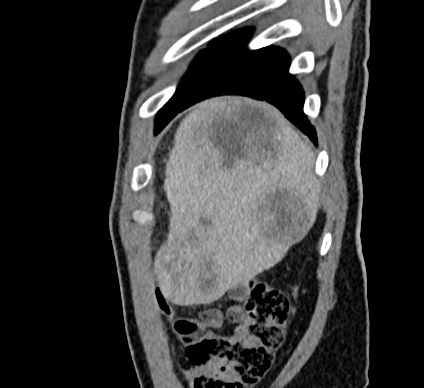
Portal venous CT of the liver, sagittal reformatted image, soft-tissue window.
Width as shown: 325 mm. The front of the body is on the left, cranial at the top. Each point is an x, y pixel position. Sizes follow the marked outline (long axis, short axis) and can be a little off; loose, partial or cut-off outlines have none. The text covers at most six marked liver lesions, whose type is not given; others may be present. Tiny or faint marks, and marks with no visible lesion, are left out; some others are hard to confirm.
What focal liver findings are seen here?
There are four marked areas on this plane; they are parts of two liver lesions. (1a) Large lobulated hypoattenuating, poorly enhancing part, in the right lobe, at (251, 134). (2) 46 x 43 mm poorly enhancing, hypoattenuating mass lesion in the right lobe, posteriorly, at (283, 215). (1b) Hypoattenuating part, in the right lobe, at (176, 267). (1c) Rounded hypoattenuating part, 12 x 10 mm, in the right lobe, at (205, 221).
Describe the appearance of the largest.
Part 1a measures about 35 HU against about 85 HU in the liver around it. Its outline is notched, as when neighboring lesions touch.